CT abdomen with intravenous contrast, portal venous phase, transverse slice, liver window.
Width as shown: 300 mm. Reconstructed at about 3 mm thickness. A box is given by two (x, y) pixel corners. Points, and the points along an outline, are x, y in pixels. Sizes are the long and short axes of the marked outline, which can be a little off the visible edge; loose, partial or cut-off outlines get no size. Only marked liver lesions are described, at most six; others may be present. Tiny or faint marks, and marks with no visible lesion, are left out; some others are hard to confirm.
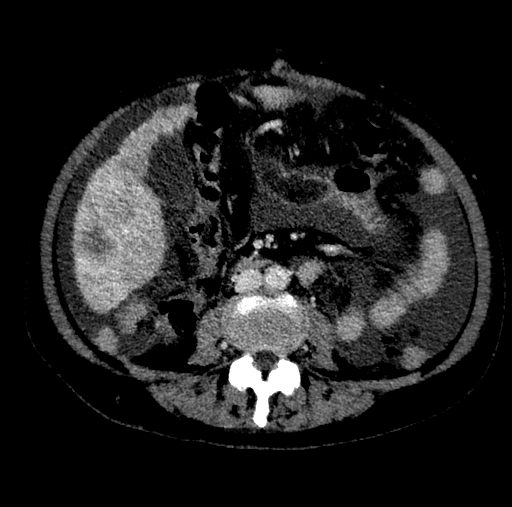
Round poorly enhancing, hypoattenuating focal lesion in the right lobe. This slice passes near its lower end. It is hypoattenuating to the liver parenchyma by about 50 HU (55 versus 105 HU). It lies at (94, 242).